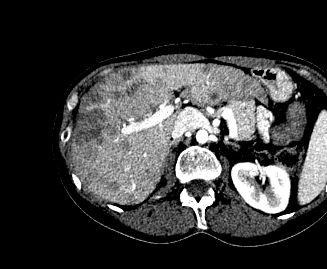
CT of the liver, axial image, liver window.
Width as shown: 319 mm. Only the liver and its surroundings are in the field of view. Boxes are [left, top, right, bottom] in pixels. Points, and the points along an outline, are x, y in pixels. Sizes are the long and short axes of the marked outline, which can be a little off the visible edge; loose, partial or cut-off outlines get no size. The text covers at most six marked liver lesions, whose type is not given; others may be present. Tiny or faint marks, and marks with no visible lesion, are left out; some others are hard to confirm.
This slice shows at least seven marked areas, which belong to at least four liver lesions. (1a) Large hypoattenuating part, in the right liver lobe, at (94, 127). (1b) 13 x 10 mm hypoattenuating part in the right lobe, within [117, 140, 129, 150]. (1c) Round hypoattenuating part, 11 x 11 mm, in the liver, within [121, 70, 132, 80]. (2) Round hypoattenuating lesion in the liver, at (213, 96). This slice passes near its lower end. (1d) Hypoattenuating part, 11 x 9 mm, in the right lobe, toward the back, within [108, 182, 118, 190]. (3) Hypoattenuating lesion, 10 x 7 mm, in the left liver lobe, within [203, 66, 212, 72]. Part 1a is hypoattenuating to the liver parenchyma by about 35 HU (70 versus 105 HU). Its outline is notched, as when neighboring lesions touch.